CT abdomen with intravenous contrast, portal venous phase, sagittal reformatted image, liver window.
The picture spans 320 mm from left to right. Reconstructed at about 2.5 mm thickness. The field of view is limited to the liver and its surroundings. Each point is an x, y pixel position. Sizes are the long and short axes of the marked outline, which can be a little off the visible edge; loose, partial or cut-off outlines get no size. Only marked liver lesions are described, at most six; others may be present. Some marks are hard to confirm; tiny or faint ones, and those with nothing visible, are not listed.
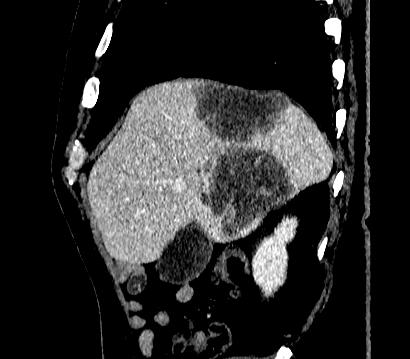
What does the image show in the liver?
There is a hypoattenuating lesion in the right liver lobe, subcapsular, measuring about 123 x 72 mm overall.
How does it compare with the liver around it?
Its attenuation is about 30 HU; the adjacent liver is about 95 HU. It could be a cluster of lesions or two adjacent lesions that have merged.